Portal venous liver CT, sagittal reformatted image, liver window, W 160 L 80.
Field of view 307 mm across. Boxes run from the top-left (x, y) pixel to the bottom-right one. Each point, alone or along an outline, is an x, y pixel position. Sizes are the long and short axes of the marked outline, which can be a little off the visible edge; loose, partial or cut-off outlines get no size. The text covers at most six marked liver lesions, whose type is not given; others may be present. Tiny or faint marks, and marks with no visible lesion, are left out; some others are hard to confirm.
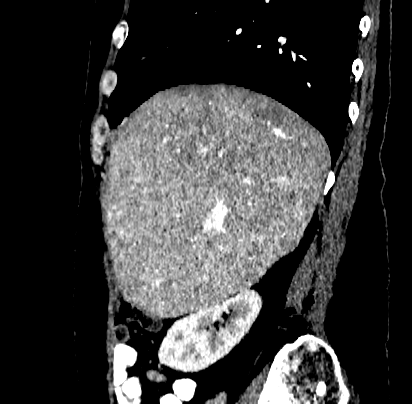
At least two marked liver lesions are seen on this plane. (1) Faintly hypoattenuating lesion, in the right hepatic lobe, posteriorly, at (268, 207). (2) Hypoattenuating lesion in the liver, at (120, 243). Lesion 1 is hypoattenuating to the liver parenchyma by about 10 HU (90 versus 100 HU). It could be a cluster of lesions or two adjacent lesions that have merged.